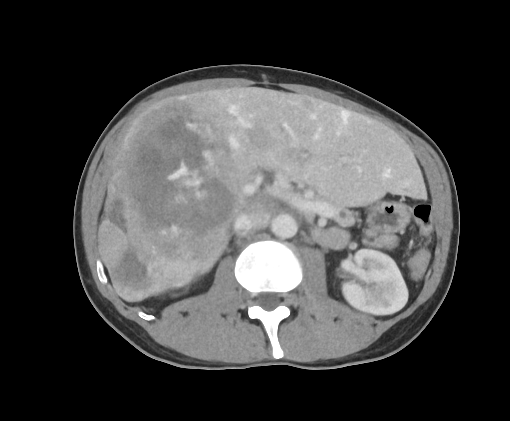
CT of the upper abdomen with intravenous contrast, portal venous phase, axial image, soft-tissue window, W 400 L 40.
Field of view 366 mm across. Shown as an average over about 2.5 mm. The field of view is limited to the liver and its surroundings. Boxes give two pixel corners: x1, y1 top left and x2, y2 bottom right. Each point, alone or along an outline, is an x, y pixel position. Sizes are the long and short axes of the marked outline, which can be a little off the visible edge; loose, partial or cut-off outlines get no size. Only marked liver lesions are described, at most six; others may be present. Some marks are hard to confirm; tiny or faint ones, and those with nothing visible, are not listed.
This slice shows three marked liver lesions. (1) Large hypoattenuating lesion, mainly in the right lobe, at (181, 189). (2) Round poorly enhancing, hypoattenuating lesion, 31 x 26 mm, in the right liver lobe, outline 129,248 136,250 146,262 150,282 149,285 143,289 132,289 124,287 118,284 113,278 112,268 124,251. (3) Oval hypoattenuating lesion, in the left hepatic lobe, at (258, 137). This slice passes near its lower end. Lesion 1 is hypoattenuating to the liver parenchyma by about 40 HU (60 versus 100 HU). It enhances unevenly, from about 40 to 110 HU.